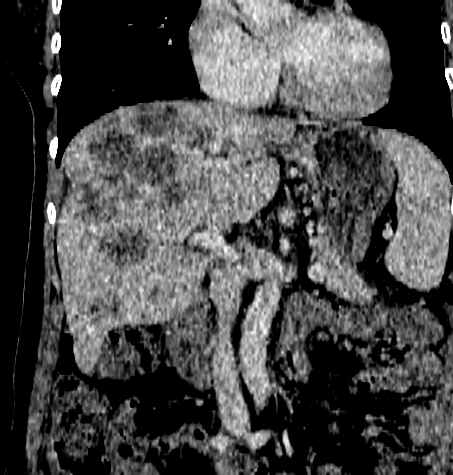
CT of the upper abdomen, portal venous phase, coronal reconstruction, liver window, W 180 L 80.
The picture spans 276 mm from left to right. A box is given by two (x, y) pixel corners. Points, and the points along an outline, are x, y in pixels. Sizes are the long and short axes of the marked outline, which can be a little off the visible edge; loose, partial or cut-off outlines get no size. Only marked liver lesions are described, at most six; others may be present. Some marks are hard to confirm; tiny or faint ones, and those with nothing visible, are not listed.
One marked liver lesion appears as three separate parts on this plane. (1a) Large hypoattenuating part, mostly in the right hepatic lobe, at (129, 155). (1b) 31 by 24 mm hypoattenuating part in the right liver lobe, outline (118, 230) (134, 230) (135, 233) (144, 233) (148, 239) (149, 248) (141, 265) (135, 265) (134, 268) (116, 268) (113, 262) (105, 258) (99, 251) (101, 239) (110, 236) (111, 233) (117, 233). (1c) Hypoattenuating part in the right liver lobe, at (101, 309). Part 1a is hypoattenuating to the liver parenchyma by about 35 HU (55 versus 90 HU). It is partially enhancing, ranging from about 25 to 95 HU. Its outline is notched, as when neighboring lesions touch.